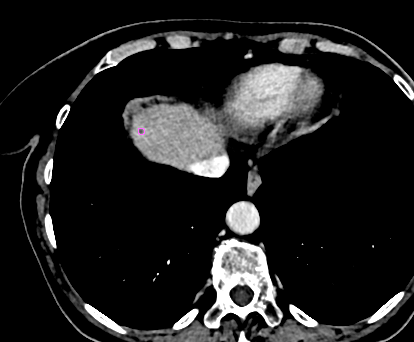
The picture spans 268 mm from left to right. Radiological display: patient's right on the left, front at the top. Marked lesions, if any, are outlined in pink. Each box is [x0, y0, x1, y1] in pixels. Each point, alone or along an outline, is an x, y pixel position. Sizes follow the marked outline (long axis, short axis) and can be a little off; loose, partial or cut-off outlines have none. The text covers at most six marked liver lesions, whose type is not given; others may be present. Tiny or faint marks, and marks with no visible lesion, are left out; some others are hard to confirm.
Portal venous liver CT, axial image, narrow liver window (level 80, width 180 HU).
Findings: A hypoattenuating lesion is seen in the liver; it measures about 4 mm on this slice. At this size it is too small to characterize.
Summary: Hypoattenuating lesion, 4 mm, in the liver.